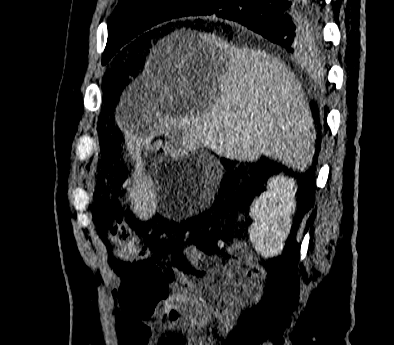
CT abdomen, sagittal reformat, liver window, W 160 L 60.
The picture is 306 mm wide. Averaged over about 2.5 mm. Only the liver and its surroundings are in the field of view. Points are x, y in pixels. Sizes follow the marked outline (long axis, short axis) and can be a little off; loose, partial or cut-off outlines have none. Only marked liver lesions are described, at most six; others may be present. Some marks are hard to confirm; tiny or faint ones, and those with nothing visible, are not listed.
Findings: A hypoattenuating lesion is seen in the right liver lobe, abutting the liver capsule; it measures about 10.0 x 6.5 cm on this plane. It measures about 40 HU against about 65 HU in the liver around it.
IMPRESSION: Hypoattenuating lesion in the right liver lobe, 10.0 cm on this plane.